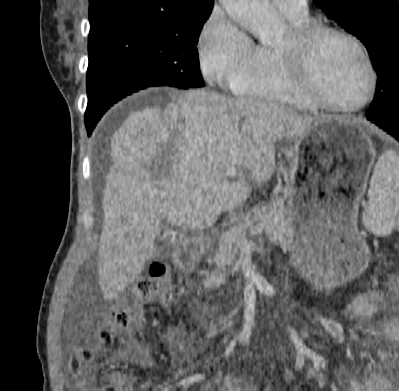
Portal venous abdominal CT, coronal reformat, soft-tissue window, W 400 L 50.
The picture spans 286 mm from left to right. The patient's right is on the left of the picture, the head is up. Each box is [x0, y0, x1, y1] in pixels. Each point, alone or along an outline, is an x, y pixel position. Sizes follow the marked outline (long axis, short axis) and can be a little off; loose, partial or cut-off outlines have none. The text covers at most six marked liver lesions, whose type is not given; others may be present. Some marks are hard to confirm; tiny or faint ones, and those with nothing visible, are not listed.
A hypoattenuating mass lesion is seen in the liver. Its attenuation is about 75 HU; the adjacent liver is about 95 HU. It enhances only in part, measuring from about 35 to 110 HU. Position: (155, 142).